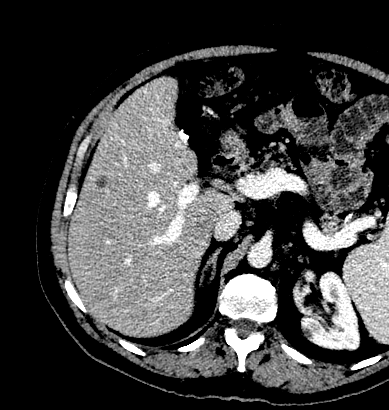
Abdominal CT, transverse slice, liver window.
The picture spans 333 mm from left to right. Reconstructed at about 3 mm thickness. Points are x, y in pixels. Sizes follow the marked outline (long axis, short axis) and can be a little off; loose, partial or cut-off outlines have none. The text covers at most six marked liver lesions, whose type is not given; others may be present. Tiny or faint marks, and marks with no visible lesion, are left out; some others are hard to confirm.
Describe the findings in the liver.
This slice shows a rounded hypoattenuating focal lesion in the right hepatic lobe, about 1.0 x 0.9 cm.
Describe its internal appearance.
It measures about 25 HU against about 70 HU in the liver around it.
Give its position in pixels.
Position: (102, 181).